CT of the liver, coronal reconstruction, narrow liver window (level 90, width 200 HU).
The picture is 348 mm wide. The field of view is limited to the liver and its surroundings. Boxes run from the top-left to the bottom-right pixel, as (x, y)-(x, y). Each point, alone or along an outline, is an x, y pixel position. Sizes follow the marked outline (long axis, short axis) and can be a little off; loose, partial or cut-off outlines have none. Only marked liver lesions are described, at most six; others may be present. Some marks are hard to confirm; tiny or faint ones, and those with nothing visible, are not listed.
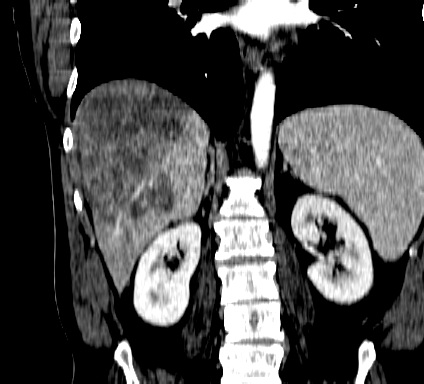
Description: Large hypoattenuating mass lesion in the right lobe. It is hypoattenuating to the liver parenchyma by about 40 HU (55 versus 95 HU). It may consist of adjoining lesions. Location on the image: (113, 164).
IMPRESSION: Large hypoattenuating mass lesion in the right lobe.